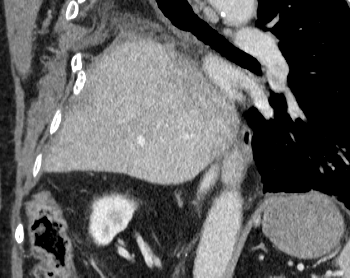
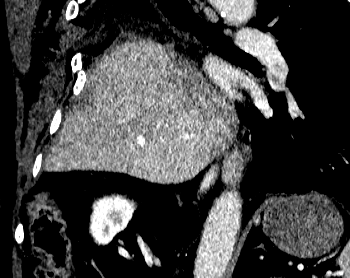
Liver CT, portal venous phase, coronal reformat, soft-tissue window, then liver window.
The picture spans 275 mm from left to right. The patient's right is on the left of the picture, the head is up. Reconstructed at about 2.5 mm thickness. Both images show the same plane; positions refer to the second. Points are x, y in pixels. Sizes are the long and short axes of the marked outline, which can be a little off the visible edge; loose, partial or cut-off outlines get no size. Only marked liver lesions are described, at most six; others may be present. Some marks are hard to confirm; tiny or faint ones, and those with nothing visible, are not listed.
{"findings": "There is a hypoattenuating mass in the liver.", "appearance": "It is hypoattenuating to the liver parenchyma by about 20 HU (90 versus 110 HU).", "position": "(193, 81).", "impression": "Hypoattenuating mass in the liver on this plane."}